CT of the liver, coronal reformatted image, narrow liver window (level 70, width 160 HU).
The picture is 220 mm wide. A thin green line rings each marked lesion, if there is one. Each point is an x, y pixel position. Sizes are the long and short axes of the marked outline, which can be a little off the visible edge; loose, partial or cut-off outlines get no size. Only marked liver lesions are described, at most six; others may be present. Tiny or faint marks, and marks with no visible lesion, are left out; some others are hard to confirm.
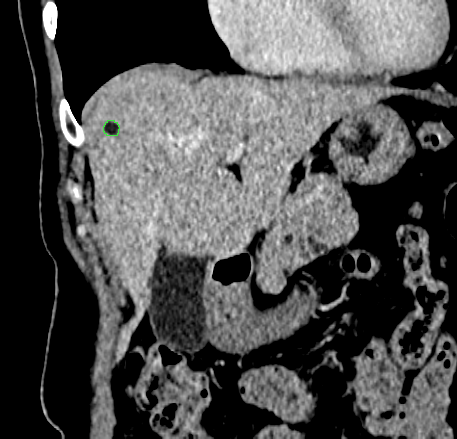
On this image: A hypoattenuating lesion is seen in the right liver lobe; it measures about 7 mm on this plane. At this size it is too small to characterize.
Summary: Hypoattenuating lesion, 7 mm, in the right liver lobe.